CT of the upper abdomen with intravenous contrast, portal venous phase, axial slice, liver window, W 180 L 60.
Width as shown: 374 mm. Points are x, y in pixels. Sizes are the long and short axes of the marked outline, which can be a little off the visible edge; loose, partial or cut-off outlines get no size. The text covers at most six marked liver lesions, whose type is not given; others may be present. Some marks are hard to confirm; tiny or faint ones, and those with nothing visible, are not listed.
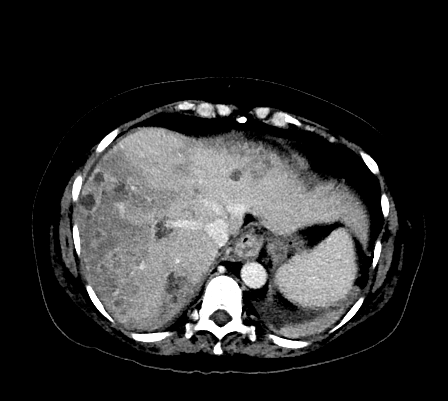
Description: There are at least six marked areas on this slice; they are parts of at least four liver lesions. (1a) Large part with heterogeneous contrast enhancement, mainly in the right lobe, at (109, 184). (1b) Slightly hypoattenuating part in the right liver lobe, posteriorly, at (108, 283). (2) Hypoattenuating mass, in the left liver lobe, at (262, 161). It is larger on the slices below. (3) 25 by 19 mm hypoattenuating, poorly enhancing lesion in the liver, at (174, 285). (1c) Hypoattenuating part, 14 by 11 mm, in the right hepatic lobe, at (161, 231). (4) 10 by 8 mm hypoattenuating lesion in the left lobe, at (236, 174). Part 1a enhances only in part, measuring from about 20 to 75 HU. Its outline is notched, as when neighboring lesions touch.
IMPRESSION: Multiple liver lesions in both lobes.